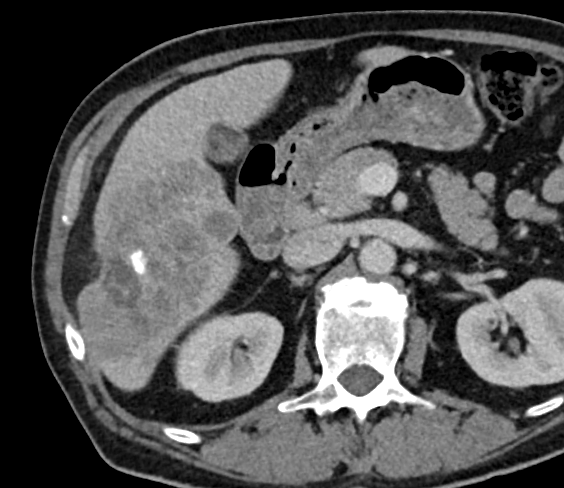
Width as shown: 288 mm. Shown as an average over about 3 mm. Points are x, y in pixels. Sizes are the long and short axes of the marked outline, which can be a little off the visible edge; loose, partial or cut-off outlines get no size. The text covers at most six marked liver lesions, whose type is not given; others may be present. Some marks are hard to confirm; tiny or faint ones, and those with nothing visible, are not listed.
CT abdomen, portal venous phase, axial slice, abdominal window (level 60, width 360 HU).
Hypoattenuating mass lesion in the right lobe, subcapsular, about 112 by 63 mm. It measures about 70 HU against about 100 HU in the liver around it. It is heterogeneous, ranging from about 35 to 100 HU.